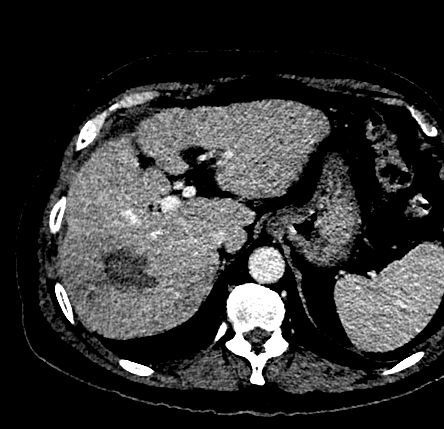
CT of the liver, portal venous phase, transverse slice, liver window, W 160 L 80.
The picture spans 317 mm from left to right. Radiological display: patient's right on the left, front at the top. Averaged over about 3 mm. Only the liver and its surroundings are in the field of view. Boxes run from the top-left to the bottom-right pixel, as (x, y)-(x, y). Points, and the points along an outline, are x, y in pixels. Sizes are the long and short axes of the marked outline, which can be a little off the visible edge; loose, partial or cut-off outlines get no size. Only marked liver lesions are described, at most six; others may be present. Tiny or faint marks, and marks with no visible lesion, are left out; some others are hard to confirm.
This slice shows two marked areas that join into one lesion outside it. (1a) 4.3 x 2.9 cm poorly enhancing, hypoattenuating part in the right hepatic lobe, outline (118, 249) (129, 249) (136, 254) (144, 256) (147, 259) (147, 272) (154, 277) (156, 283) (153, 286) (143, 290) (121, 290) (105, 283) (103, 281) (104, 266) (102, 259) (106, 254). (1b) Hypoattenuating part, 0.5 cm, in the right liver lobe, posteriorly, within (87, 292)-(93, 298). Part 1a measures about 40 HU against about 80 HU in the liver around it.